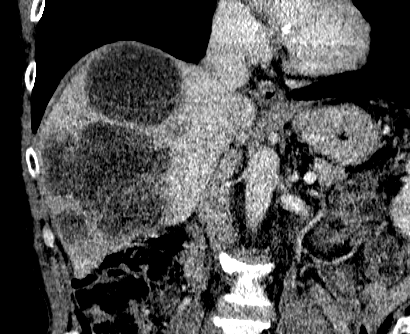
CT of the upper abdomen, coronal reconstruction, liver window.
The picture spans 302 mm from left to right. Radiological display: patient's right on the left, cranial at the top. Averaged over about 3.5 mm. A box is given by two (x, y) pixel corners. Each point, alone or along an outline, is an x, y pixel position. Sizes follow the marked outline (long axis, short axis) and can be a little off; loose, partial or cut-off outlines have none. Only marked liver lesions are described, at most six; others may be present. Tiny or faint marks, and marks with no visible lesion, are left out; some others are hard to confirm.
Findings: This plane shows a large hypoattenuating lesion in the right hepatic lobe. It measures about 30 HU against about 80 HU in the liver around it. It could be a cluster of lesions or two adjacent lesions that have merged. It lies at (115, 171).
Summary: Large hypoattenuating lesion in the right hepatic lobe.